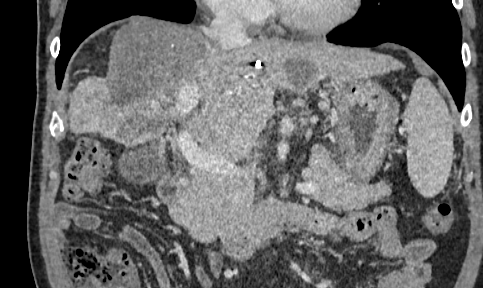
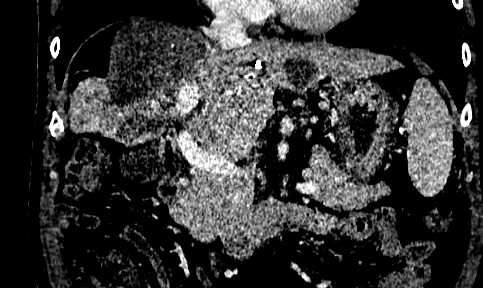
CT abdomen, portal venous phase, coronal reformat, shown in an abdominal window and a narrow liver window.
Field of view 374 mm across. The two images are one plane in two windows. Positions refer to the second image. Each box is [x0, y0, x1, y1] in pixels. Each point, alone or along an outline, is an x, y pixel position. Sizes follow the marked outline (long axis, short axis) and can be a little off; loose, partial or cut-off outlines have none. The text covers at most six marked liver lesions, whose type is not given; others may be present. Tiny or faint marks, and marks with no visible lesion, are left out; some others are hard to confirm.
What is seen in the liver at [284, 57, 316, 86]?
Rounded hypoattenuating, poorly enhancing lesion in the left lobe, about 26 x 22 mm. Its attenuation is about 35 HU; the adjacent liver is about 90 HU.
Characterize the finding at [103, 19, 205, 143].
Lobulated hypoattenuating mass lesion in the right hepatic lobe, subcapsular, about 102 x 64 mm overall. It is hypoattenuating to the liver parenchyma by about 45 HU (45 versus 90 HU). It is partially enhancing, ranging from about 15 to 80 HU. It may consist of adjoining lesions.